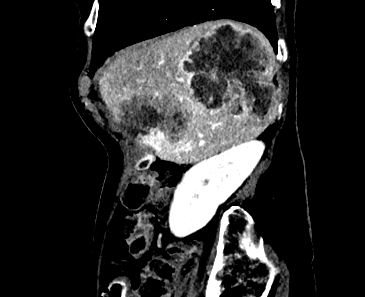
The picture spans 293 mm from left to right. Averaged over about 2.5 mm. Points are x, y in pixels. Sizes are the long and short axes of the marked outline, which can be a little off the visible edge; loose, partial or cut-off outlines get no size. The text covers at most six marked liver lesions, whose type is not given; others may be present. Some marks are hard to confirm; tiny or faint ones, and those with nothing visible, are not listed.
Abdominal CT, sagittal reformat, liver window, W 200 L 110.
Two marked liver lesions are seen on this plane. (1) Large hypoattenuating mass, in the right liver lobe, at (228, 68). (2) Hypoattenuating lesion, 58 by 37 mm, in the right hepatic lobe, at (138, 116). Lesion 1's attenuation is about 55 HU; the adjacent liver is about 130 HU. It is heterogeneous, ranging from about 25 to 115 HU. It is well circumscribed.